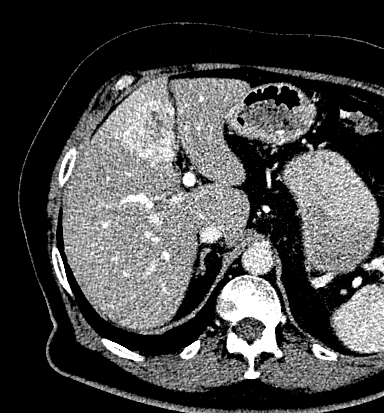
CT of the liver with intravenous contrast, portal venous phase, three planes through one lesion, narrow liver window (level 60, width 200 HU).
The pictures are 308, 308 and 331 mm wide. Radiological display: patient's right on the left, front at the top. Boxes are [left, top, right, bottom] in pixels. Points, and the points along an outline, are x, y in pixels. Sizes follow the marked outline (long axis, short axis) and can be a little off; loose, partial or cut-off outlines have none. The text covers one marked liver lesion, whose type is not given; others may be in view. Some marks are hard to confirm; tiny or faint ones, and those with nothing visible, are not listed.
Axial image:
A mass lesion with heterogeneous enhancement is seen in the liver; it measures about 4.6 x 4.0 cm on this slice. Its values run from about 65 to 145 HU. Position: [124, 105, 173, 157].
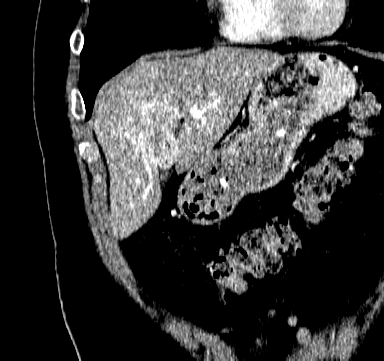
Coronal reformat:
Position: (147, 129).
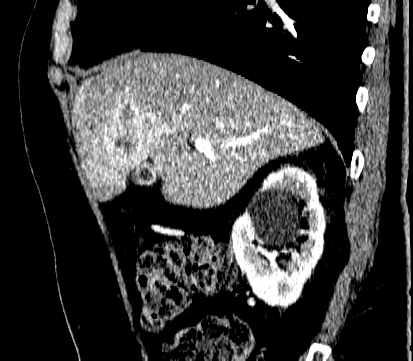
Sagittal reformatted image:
It lies at (128, 143).
IMPRESSION: Mass lesion with heterogeneous enhancement in the liver.